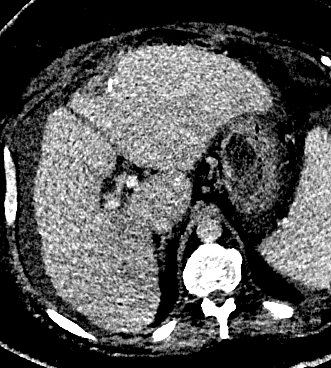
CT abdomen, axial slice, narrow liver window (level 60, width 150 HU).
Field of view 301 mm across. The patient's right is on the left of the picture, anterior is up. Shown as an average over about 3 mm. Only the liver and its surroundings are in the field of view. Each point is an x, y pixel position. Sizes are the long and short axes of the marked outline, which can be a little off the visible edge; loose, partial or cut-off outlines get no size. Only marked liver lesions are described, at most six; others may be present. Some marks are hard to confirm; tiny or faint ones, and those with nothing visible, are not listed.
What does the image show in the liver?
No liver lesion is outlined on this slice.